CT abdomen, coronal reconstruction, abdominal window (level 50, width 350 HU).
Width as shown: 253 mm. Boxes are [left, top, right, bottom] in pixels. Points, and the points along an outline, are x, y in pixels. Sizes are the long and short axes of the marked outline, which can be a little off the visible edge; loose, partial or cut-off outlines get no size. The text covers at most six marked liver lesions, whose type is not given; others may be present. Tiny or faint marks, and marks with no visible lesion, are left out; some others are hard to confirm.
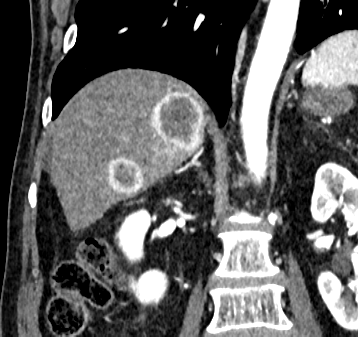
- Findings: Two focal liver lesions are marked on this plane. (1) Lesion mainly in the right lobe, at (178, 117). This plane passes near its edge. (2) Heterogeneous lesion, in the right hepatic lobe, at (125, 175).
- Appearance: Lesion 1 is heterogeneous, ranging from about 15 to 80 HU. It is well defined.
- Impression: Multiple liver lesions in the right lobe.